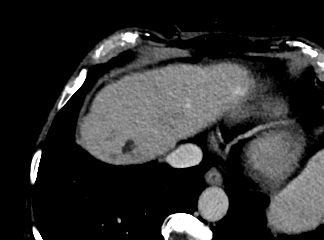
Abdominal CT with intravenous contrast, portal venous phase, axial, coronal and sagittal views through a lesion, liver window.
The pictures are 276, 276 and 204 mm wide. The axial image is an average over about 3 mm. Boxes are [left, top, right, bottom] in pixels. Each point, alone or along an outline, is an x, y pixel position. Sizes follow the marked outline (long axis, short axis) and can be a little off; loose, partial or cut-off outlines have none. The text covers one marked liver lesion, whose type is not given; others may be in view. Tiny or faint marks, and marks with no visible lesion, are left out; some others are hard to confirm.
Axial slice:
This slice shows an ovoid hypoattenuating lesion in the liver, about 13 x 10 mm. It is hypoattenuating to the liver parenchyma by about 65 HU (25 versus 90 HU). It is well circumscribed. Its edge follows 127,140 132,140 135,146 130,152 124,153 122,151 122,147.
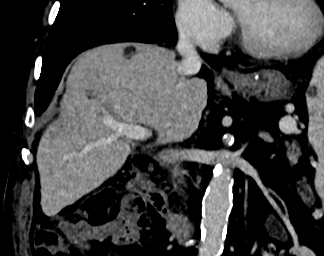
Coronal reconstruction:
13 x 10 mm. Its outline runs through 127,46 133,46 135,48 135,53 129,59 125,58 123,55 124,48.
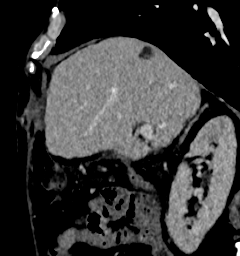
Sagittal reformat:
13 x 11 mm. Its outline runs through 145,46 150,47 152,50 151,57 147,59 139,57 141,50.
Impression: The lesion is 1.2 x 1.3 x 1.2 cm in extent (transverse x anteroposterior x craniocaudal), about 0.78 mL.